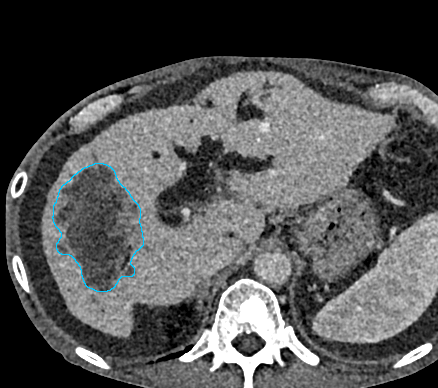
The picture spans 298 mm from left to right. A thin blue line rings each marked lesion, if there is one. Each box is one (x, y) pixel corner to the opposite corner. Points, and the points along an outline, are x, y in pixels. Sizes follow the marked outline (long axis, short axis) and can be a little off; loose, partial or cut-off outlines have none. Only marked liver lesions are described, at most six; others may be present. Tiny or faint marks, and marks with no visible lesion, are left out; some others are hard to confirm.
Abdominal CT, portal venous phase, axial slice, liver window, W 200 L 80.
There is a hypoattenuating lesion in the right liver lobe, measuring about 86 x 59 mm. It is hypoattenuating to the liver parenchyma by about 50 HU (45 versus 95 HU). It enhances only in part, measuring from about 20 to 80 HU.